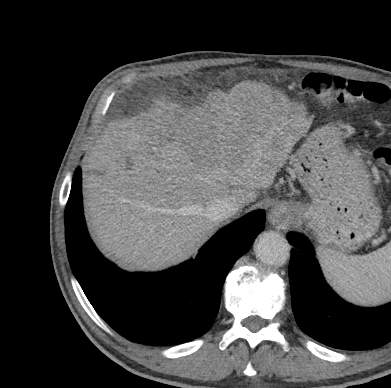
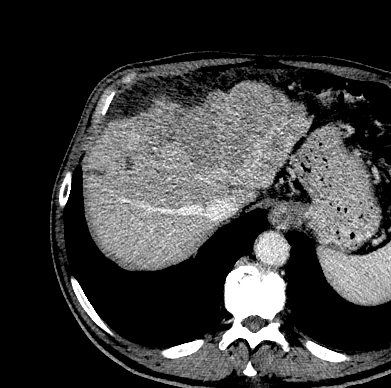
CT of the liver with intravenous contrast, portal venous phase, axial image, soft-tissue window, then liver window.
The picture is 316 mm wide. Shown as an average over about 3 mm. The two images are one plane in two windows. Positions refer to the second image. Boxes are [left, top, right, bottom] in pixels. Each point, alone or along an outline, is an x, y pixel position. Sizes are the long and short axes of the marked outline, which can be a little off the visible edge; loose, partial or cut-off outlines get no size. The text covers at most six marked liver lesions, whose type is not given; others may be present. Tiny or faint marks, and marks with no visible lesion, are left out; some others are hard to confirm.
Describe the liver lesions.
This slice shows three marked liver lesions. (1) Large nearly isoattenuating lesion mostly in the left hepatic lobe, at (224, 136). (2) Hypoattenuating lesion, 1.0 x 0.8 cm, in the right lobe, outline 126,157 130,157 132,162 131,167 128,169 123,164 123,161. (3) Hypoattenuating lesion in the right lobe, at (97, 172).
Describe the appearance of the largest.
Lesion 1's attenuation is about 65 HU; the adjacent liver is about 70 HU.